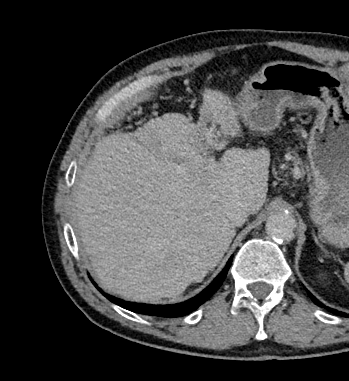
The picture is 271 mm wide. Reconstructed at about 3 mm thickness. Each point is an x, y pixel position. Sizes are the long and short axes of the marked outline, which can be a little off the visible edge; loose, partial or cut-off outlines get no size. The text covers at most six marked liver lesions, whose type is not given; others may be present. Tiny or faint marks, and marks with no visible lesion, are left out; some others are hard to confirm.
Abdominal CT with intravenous contrast, portal venous phase, transverse slice, abdominal window (level 50, width 350 HU).
FINDINGS: No marked lesion here.